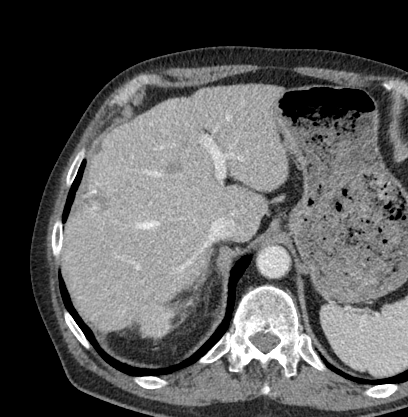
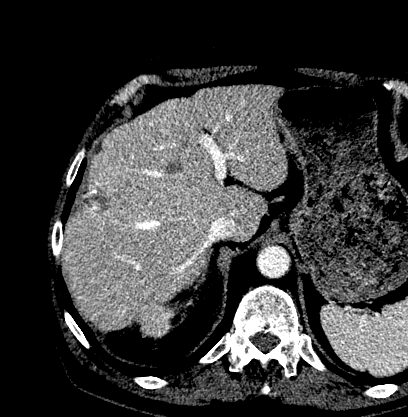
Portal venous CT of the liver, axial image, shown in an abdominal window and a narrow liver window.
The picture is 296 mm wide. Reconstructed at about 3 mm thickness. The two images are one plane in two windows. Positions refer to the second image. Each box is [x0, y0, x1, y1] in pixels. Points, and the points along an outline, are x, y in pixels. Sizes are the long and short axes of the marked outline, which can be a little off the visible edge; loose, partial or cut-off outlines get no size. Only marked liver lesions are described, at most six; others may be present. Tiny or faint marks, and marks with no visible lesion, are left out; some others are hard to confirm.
On this image: This slice shows at least two marked liver lesions. (1) 19 by 13 mm hypoattenuating focal lesion in the right liver lobe, within [83, 192, 107, 211]. (2) Hypoattenuating lesion in the liver, at (174, 167). It is larger on the slices above. Lesion 1 measures about 80 HU against about 110 HU in the liver around it.
IMPRESSION: Multiple liver lesions, up to 1.9 cm here.